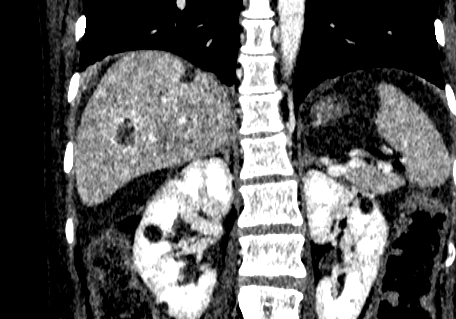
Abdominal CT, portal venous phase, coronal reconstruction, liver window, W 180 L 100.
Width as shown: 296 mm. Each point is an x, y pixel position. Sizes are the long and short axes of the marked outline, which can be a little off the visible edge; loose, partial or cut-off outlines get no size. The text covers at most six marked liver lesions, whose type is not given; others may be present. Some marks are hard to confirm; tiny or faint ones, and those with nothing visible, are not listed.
This plane shows two marked liver lesions. (1) 1.6 x 1.2 cm ovoid poorly enhancing, hypoattenuating focal lesion in the right liver lobe, at (125, 135). (2) 1.2 x 1.0 cm poorly enhancing, hypoattenuating lesion in the right hepatic lobe, at (189, 74). Lesion 1's attenuation is about 60 HU; the adjacent liver is about 125 HU.